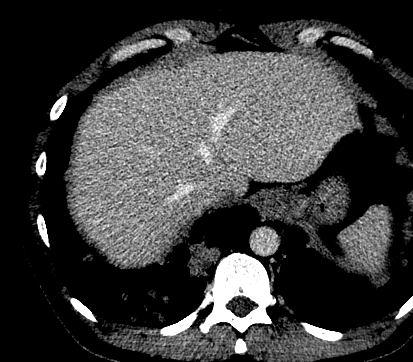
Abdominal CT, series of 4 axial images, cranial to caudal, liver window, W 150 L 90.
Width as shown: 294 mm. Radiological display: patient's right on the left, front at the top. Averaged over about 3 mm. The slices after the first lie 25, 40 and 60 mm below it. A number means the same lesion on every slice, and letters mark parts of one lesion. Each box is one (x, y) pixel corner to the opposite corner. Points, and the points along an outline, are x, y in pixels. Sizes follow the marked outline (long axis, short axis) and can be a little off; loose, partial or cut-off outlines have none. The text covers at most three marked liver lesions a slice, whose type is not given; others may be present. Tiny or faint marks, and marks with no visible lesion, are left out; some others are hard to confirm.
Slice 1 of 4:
(1) This slice shows a hypoattenuating focal lesion in the liver, subcapsular. It measures about 55 HU against about 90 HU in the liver around it. Position: (229, 198).
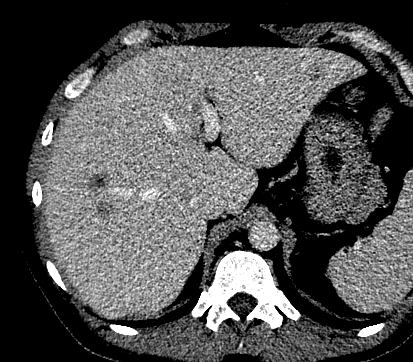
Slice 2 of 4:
Three focal liver lesions are marked on this slice. (2) Hypoattenuating lesion, 15 x 12 mm, in the right hepatic lobe, within (88, 174) to (106, 190). (3) 12 x 12 mm round hypoattenuating focal lesion in the right lobe, within (96, 201) to (112, 217). (4) Hypoattenuating lesion, in the left lobe, at (317, 75). Lesion 2's attenuation is about 60 HU; the adjacent liver is about 100 HU.
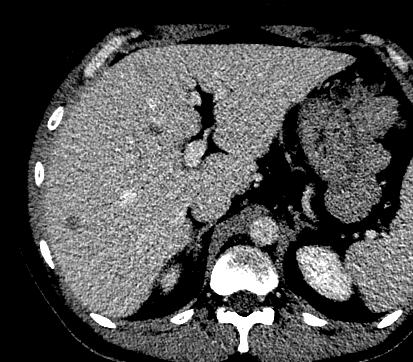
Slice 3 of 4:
Two focal liver lesions are marked on this slice. (5) Hypoattenuating lesion, 11 x 11 mm, in the right lobe, within (65, 216) to (80, 230). (6) Hypoattenuating lesion, 6 x 4 mm, in the liver, within (152, 128) to (159, 133). Lesion 6 is too small to characterize. Lesion 5 measures about 75 HU against about 100 HU in the liver around it.
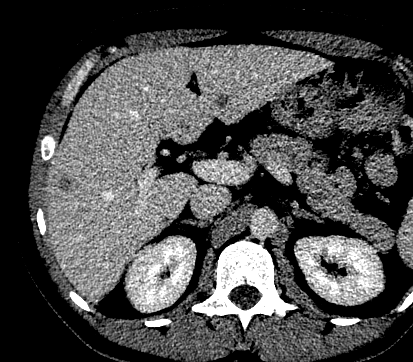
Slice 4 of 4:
Two marked liver lesions are seen on this slice. (7) 13 x 12 mm rounded hypoattenuating lesion in the right liver lobe, within (56, 175) to (73, 191). (8) Rounded hypoattenuating lesion, 12 x 10 mm, in the left liver lobe, within (214, 94) to (229, 107). Lesion 7 measures about 70 HU against about 95 HU in the liver around it.
Impression: More than 15 liver lesions are marked in the scan in both lobes. The largest spans 15 mm transverse, 14 mm anteroposterior and 16 mm craniocaudal, volume about 1.3 mL.